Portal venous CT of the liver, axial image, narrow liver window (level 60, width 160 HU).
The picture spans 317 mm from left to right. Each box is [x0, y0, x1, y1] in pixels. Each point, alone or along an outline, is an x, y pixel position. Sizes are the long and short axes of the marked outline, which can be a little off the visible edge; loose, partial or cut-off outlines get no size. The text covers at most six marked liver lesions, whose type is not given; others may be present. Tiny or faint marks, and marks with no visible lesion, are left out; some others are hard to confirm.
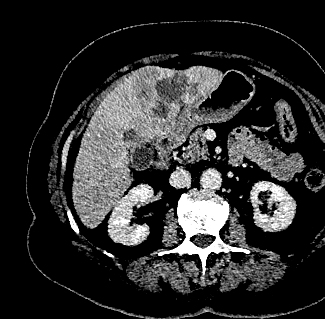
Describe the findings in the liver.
Two focal liver lesions are marked on this slice. (1) Large lobulated poorly enhancing, hypoattenuating mass lesion, mainly in the left lobe, at (172, 90). (2) Hypoattenuating, poorly enhancing lesion in the right lobe, at (131, 136).
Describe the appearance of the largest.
Lesion 1 measures about 45 HU against about 75 HU in the liver around it. It could be a cluster of lesions or two adjacent lesions that have merged.